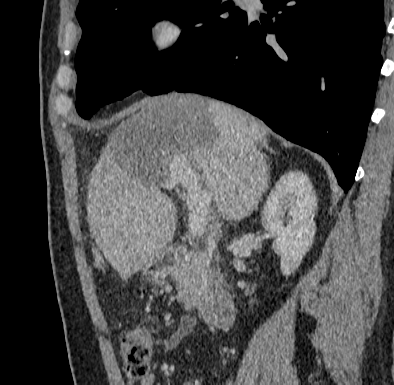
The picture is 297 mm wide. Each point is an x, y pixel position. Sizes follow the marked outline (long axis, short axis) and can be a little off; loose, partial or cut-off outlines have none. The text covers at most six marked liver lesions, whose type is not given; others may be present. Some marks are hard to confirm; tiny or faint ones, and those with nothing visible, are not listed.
CT of the liver, sagittal reformatted image, soft-tissue window.
FINDINGS: There is a hypoattenuating lesion in the liver, abutting the liver capsule, measuring about 84 by 54 mm. It is hypoattenuating to the liver parenchyma by about 40 HU (40 versus 80 HU).
Impression: Hypoattenuating lesion, 8.4 cm, in the liver.